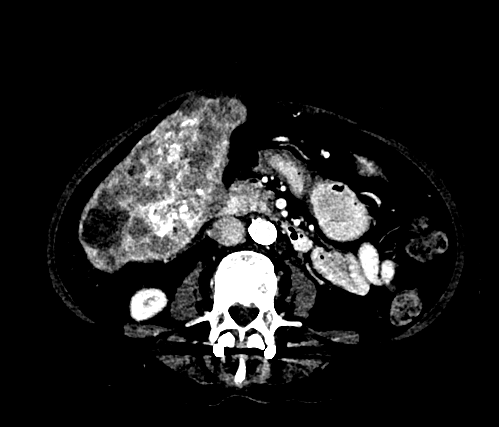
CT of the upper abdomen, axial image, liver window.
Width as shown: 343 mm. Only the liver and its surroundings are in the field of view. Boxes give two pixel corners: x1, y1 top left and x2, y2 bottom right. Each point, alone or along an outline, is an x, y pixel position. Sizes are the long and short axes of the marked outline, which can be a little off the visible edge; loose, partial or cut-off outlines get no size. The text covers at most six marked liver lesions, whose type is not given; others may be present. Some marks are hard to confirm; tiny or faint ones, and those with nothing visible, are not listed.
On this image: This slice shows two marked areas that join into one lesion outside it. (1a) Large heterogeneous part, in the liver, at (181, 160). (1b) Hypoattenuating part, in the left hepatic lobe, at (367, 167). Part 1a is heterogeneous, ranging from about 40 to 175 HU. It may consist of adjoining lesions.